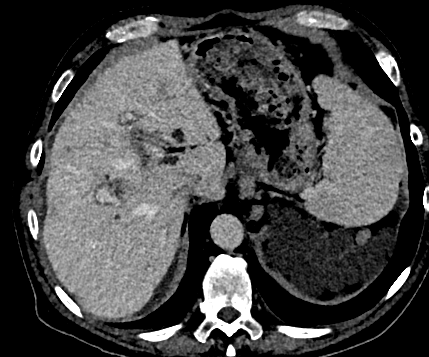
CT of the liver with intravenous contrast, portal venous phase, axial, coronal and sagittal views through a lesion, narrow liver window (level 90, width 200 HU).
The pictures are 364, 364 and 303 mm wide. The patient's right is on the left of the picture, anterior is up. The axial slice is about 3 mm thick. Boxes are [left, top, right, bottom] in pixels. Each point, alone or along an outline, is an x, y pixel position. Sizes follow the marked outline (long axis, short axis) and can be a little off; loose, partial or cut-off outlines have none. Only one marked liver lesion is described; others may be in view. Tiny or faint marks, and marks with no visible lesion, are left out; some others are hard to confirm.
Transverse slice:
Hypoattenuating lesion in the liver, about 12 x 9 mm. It is hypoattenuating to the liver parenchyma by about 90 HU (10 versus 100 HU). Its margin is well defined. Location on the image: [172, 129, 183, 142].
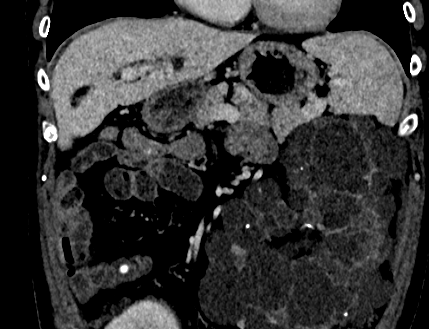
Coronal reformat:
13 x 10 mm. Position: [171, 57, 183, 70].
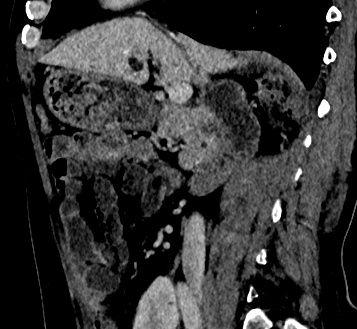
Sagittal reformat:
14 x 10 mm. Its bounding box is [129, 57, 142, 71].
Conclusion: The lesion is 1.2 x 1.2 x 1.4 cm in extent (transverse x anteroposterior x craniocaudal), about 0.79 mL.